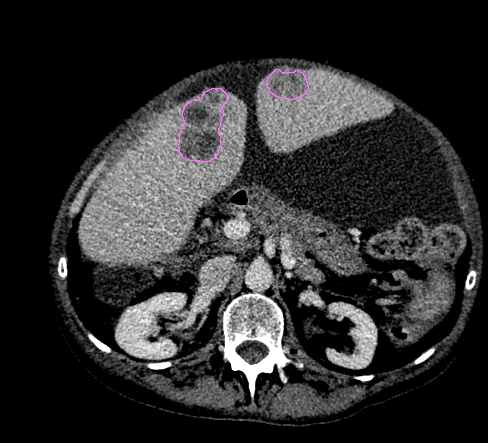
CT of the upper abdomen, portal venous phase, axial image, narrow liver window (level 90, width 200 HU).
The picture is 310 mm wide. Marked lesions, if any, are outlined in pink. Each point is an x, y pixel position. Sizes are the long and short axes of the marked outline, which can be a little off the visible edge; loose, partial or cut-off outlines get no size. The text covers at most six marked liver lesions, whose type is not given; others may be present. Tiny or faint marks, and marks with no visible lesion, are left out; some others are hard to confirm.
This slice shows two marked liver lesions. (1) Hypoattenuating mass lesion, 49 x 26 mm, mainly in the left lobe, at (199, 140). (2) 26 x 17 mm ovoid hypoattenuating lesion in the left lobe, at (292, 85). Lesion 1 is hypoattenuating to the liver parenchyma by about 40 HU (65 versus 105 HU). It is partially enhancing, ranging from about 35 to 95 HU.